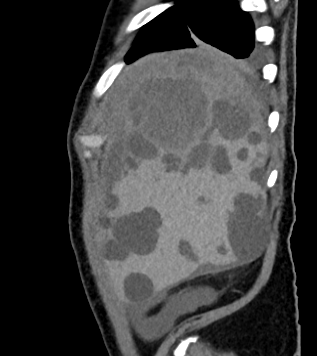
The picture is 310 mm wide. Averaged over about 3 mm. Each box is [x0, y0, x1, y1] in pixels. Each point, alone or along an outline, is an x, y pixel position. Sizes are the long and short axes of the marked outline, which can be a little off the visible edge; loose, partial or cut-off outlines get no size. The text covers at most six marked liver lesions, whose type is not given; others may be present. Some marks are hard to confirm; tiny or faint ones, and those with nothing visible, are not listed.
Portal venous liver CT, sagittal reformat, soft-tissue window, W 360 L 60.
On this image: This plane shows at least nine marked areas, which belong to at least six liver lesions. (1a) Large hypoattenuating part in the right hepatic lobe, at (174, 114). (1b) Hypoattenuating part, 7.0 x 7.0 cm overall, in the right hepatic lobe, outline 110,194 118,199 115,208 105,211 112,222 146,207 159,214 161,224 157,241 147,254 130,252 123,260 103,257 102,244 111,232 99,228 96,221 104,210 105,198. (1c) Hypoattenuating part, 6.4 x 4.5 cm, in the right hepatic lobe, outline 243,194 255,195 259,201 262,201 261,211 267,214 271,228 271,232 268,234 267,241 265,242 267,243 263,245 263,250 259,256 249,259 241,259 235,255 228,240 227,215 233,211 235,205 234,200. (2) Rounded hypoattenuating lesion, 3.2 x 3.1 cm, in the right lobe, outline 132,272 139,272 145,274 151,281 153,286 153,292 151,296 140,302 130,301 126,298 124,293 124,280 126,278 126,276. (3) 2.6 x 1.2 cm hypoattenuating focal lesion in the right hepatic lobe, outline 181,240 186,241 188,243 191,250 197,257 196,261 189,260 180,252 179,242. (1d) Hypoattenuating part, 1.9 x 1.3 cm, in the right lobe, toward the back, outline 254,164 259,164 262,169 262,177 259,182 251,179 250,177 250,172. Part 1a is hypoattenuating to the liver parenchyma by about 30 HU (30 versus 60 HU). It could be a cluster of lesions or two adjacent lesions that have merged.
Summary: Multiple liver lesions in the right lobe. All are hypoattenuating to the liver.